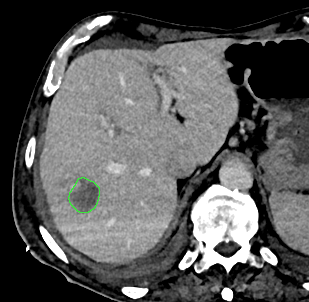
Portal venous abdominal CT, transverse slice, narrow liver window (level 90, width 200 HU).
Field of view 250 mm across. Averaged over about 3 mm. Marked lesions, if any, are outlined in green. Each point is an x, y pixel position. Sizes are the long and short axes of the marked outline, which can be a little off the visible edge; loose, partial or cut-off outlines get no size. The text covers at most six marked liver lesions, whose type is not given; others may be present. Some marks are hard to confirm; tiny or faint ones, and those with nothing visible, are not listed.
Hypoattenuating lesion in the right lobe, about 27 by 24 mm. It is hypoattenuating to the liver parenchyma by about 40 HU (65 versus 105 HU).